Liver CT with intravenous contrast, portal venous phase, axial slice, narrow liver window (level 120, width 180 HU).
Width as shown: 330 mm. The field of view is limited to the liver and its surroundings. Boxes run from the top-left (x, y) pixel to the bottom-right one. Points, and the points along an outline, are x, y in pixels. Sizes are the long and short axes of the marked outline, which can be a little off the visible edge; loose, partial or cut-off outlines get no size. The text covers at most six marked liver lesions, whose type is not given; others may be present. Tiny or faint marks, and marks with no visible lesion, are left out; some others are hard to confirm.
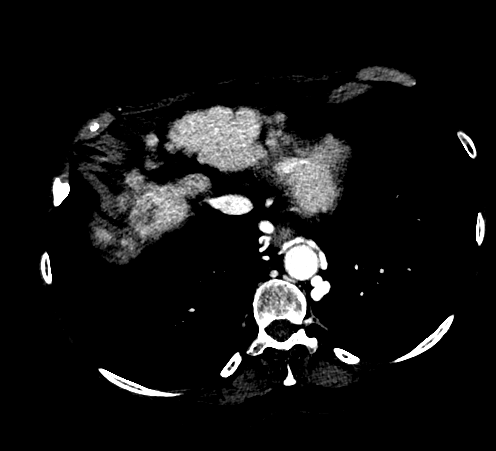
FINDINGS: A lobulated hypoattenuating lesion is seen in the right lobe. It measures about 80 HU against about 155 HU in the liver around it. It is partially enhancing, ranging from about 30 to 130 HU. It may consist of adjoining lesions. It lies at (118, 236).
Conclusion: Lobulated hypoattenuating lesion in the right lobe.